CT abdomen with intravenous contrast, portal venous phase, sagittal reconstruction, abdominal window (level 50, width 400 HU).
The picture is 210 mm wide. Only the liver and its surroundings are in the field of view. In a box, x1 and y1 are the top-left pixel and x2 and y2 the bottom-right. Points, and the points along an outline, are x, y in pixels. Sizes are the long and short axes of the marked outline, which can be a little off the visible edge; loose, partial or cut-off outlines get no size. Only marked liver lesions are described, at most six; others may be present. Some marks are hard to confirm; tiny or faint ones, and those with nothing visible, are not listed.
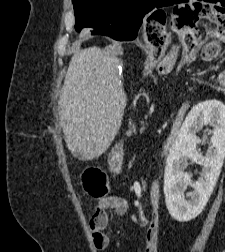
A hypoattenuating lesion is seen in the liver; it measures about 10 x 8 mm on this plane. It is hypoattenuating to the liver parenchyma by about 65 HU (20 versus 85 HU). Outline: 74,151 82,152 83,153 82,158 77,158.